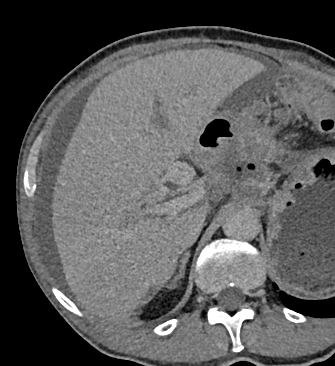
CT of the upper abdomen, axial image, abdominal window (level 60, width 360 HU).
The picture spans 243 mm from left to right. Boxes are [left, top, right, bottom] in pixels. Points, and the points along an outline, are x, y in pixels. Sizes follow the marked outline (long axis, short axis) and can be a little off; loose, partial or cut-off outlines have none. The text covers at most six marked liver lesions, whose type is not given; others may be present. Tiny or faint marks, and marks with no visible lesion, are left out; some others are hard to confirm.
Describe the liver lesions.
Two focal liver lesions are marked on this slice. (1) Hypoattenuating focal lesion, in the liver, at (160, 121). (2) Hypoattenuating lesion, in the right hepatic lobe, at (127, 220). This slice passes near its upper end.
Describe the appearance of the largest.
Lesion 1 is hypoattenuating to the liver parenchyma by about 40 HU (35 versus 75 HU).